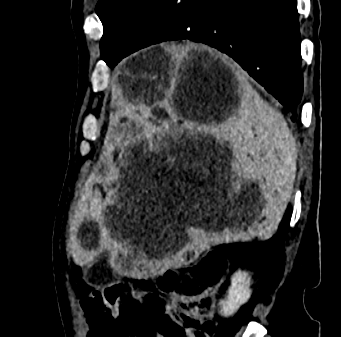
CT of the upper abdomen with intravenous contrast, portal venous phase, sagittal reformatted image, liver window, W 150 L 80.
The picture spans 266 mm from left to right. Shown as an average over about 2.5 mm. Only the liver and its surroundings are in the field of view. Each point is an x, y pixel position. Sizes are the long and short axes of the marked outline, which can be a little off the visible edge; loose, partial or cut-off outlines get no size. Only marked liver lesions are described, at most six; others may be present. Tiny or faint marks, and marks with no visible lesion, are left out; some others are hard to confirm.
FINDINGS: There are five marked areas on this plane; they are parts of three liver lesions. (1a) Large lobulated hypoattenuating part in the right liver lobe, at (171, 182). (1b) Hypoattenuating part, 9.8 x 5.8 cm, in the right liver lobe, subcapsular, at (203, 89). (2) 2.6 x 1.9 cm oval hypoattenuating focal lesion in the right liver lobe, toward the front, at (88, 232). (1c) 0.9 cm hypoattenuating part in the right liver lobe, toward the front, at (101, 168). (3) 0.8 cm hypoattenuating lesion in the right liver lobe, at (188, 255). Lesion 3 is too small to characterize. Part 1a is hypoattenuating to the liver parenchyma by about 50 HU (30 versus 80 HU). It could be a cluster of lesions or two adjacent lesions that have merged.
Conclusion: Multiple liver lesions in the right lobe. All are hypoattenuating to the liver.